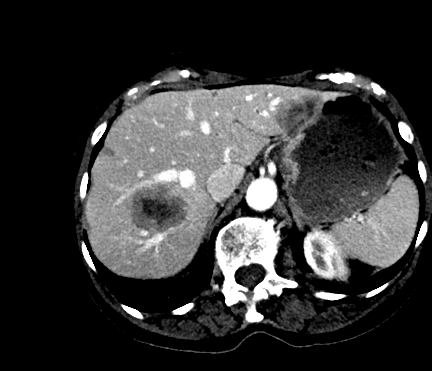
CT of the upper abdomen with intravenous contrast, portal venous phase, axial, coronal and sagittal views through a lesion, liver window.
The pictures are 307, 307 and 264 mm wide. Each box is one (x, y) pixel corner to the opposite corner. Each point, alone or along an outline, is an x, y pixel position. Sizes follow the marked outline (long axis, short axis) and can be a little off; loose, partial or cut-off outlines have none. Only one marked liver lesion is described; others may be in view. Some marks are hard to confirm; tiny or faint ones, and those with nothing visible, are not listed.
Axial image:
A hypoattenuating lesion is seen mainly in the left lobe; it measures about 32 x 24 mm on this slice. Its attenuation is about 70 HU; the adjacent liver is about 125 HU. It shows heterogeneous contrast enhancement, from about 45 to 100 HU. Position: (275, 97) to (316, 134).
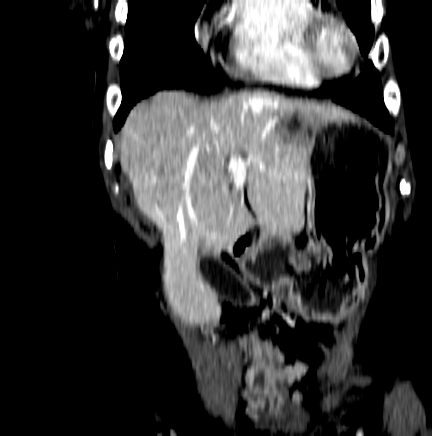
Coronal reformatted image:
28 x 25 mm. Position: (275, 113) to (313, 147).
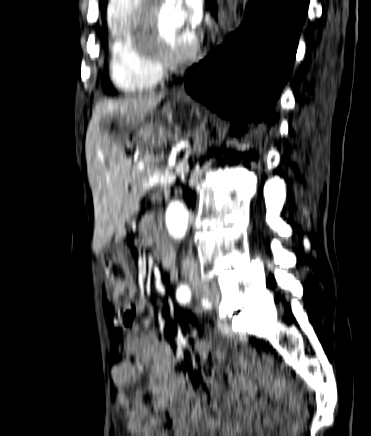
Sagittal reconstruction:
Position: (119, 131).
Summary: Hypoattenuating lesion mainly in the left lobe.